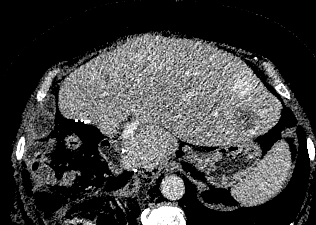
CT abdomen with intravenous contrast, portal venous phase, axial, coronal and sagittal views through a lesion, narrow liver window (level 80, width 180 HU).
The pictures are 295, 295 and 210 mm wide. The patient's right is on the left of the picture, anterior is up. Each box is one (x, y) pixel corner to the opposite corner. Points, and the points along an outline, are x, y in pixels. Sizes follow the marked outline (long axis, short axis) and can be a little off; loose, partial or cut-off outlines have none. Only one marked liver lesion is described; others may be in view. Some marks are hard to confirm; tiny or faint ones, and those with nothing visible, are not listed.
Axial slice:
Round hypoattenuating focal lesion in the liver, about 2.3 x 2.1 cm. It measures about 65 HU against about 95 HU in the liver around it. Its outline runs through 240,108 249,108 257,115 257,120 253,127 247,129 240,129 236,126 234,121 234,114.
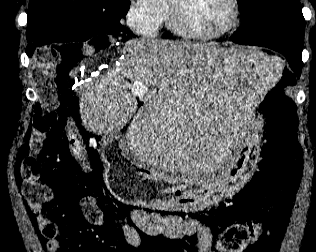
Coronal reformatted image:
It lies at (245, 81).
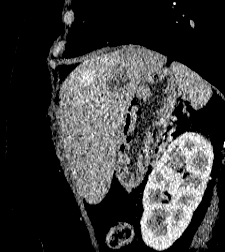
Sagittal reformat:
2.7 x 2.0 cm. Outline: 119,66 122,66 126,70 129,78 129,82 124,91 114,93 108,90 107,81.
Impression: Round hypoattenuating focal lesion in the liver.